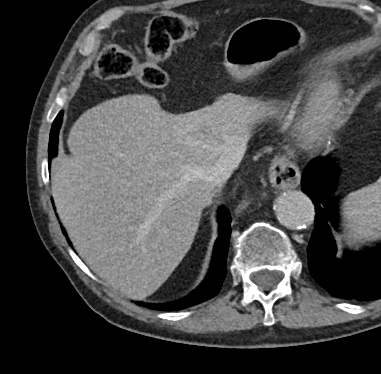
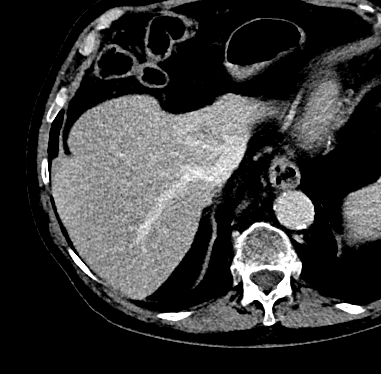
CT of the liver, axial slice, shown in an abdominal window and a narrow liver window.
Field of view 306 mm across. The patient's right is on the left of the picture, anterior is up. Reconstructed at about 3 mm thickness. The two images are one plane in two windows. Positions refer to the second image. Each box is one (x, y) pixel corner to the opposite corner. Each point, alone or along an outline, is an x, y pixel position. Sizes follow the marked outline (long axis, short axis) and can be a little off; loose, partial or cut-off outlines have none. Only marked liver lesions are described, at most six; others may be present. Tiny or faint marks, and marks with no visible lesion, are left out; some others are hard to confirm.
FINDINGS: A lesion is seen in the liver. It is larger on the slices below. Location on the image: (214, 127).
Summary: Lesion in the liver.